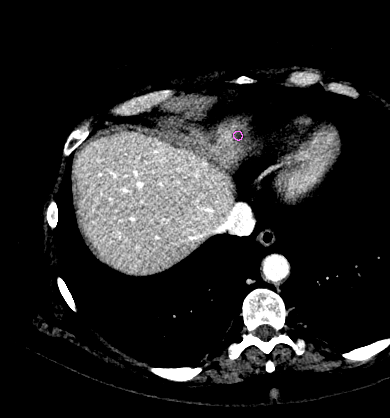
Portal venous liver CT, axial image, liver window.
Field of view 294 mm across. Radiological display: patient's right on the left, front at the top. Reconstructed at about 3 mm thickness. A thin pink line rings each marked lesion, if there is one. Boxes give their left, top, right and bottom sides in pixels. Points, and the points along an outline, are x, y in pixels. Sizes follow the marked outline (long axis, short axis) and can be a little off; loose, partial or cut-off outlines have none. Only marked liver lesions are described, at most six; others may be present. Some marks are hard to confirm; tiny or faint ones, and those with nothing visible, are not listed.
Findings: Hypoattenuating lesion in the left liver lobe, about 6 mm.
Impression: Hypoattenuating lesion in the left liver lobe, up to 6 mm here.